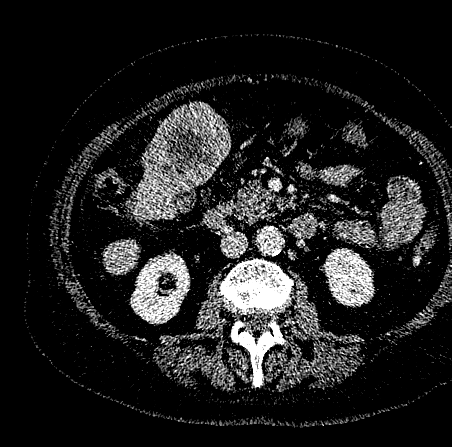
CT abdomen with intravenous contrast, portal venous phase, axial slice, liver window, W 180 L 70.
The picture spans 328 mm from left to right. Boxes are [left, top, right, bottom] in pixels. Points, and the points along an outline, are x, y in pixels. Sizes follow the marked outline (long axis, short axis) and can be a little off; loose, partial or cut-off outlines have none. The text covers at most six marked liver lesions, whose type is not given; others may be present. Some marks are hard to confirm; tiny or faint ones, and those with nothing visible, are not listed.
- Findings: There is a hypoattenuating, poorly enhancing mass in the liver.
- Appearance: It is hypoattenuating to the liver parenchyma by about 35 HU (45 versus 80 HU).
- Position: (195, 156).
- Impression: Hypoattenuating, poorly enhancing mass in the liver on this slice.